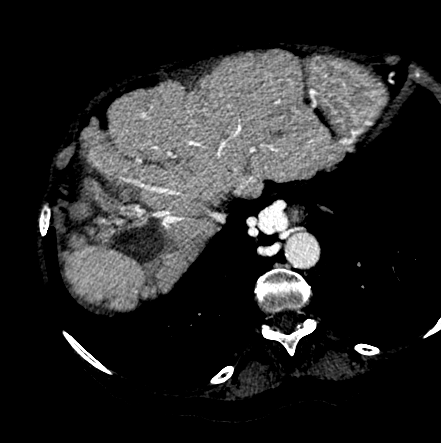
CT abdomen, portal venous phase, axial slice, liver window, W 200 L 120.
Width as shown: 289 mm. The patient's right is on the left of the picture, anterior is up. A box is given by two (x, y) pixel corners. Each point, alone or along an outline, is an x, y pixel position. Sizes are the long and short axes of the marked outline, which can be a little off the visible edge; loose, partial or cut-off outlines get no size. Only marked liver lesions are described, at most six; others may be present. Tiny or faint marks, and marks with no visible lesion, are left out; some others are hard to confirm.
{"findings": "A hypoattenuating mass lesion is seen in the right lobe.", "appearance": "It measures about 55 HU against about 120 HU in the liver around it. It enhances only in part, measuring from about 35 to 120 HU.", "position": "It lies at (142, 244).", "impression": "Hypoattenuating mass lesion in the right lobe on this slice."}